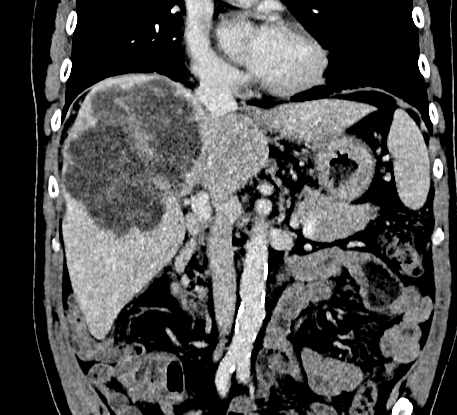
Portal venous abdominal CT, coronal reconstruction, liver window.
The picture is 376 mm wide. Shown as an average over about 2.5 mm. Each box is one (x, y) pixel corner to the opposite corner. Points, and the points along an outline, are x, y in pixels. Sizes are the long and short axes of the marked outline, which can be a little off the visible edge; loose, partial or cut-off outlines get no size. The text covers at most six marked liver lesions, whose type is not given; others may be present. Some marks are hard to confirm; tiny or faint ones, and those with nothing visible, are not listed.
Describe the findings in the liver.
A large poorly enhancing, hypoattenuating lesion is seen in the right hepatic lobe.
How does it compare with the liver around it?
It measures about 35 HU against about 85 HU in the liver around it.
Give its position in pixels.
Position: (144, 141).